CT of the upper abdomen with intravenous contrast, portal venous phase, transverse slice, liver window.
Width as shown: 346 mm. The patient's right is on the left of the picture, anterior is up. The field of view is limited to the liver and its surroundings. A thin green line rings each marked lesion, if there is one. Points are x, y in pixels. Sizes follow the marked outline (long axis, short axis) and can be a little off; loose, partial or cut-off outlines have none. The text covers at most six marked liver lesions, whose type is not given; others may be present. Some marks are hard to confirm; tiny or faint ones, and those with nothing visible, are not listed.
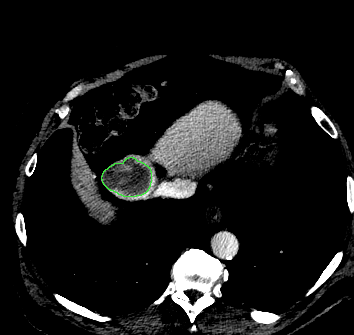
Hypoattenuating, poorly enhancing mass lesion in the liver, abutting the liver capsule, about 48 x 37 mm. Its attenuation is about 50 HU; the adjacent liver is about 100 HU.